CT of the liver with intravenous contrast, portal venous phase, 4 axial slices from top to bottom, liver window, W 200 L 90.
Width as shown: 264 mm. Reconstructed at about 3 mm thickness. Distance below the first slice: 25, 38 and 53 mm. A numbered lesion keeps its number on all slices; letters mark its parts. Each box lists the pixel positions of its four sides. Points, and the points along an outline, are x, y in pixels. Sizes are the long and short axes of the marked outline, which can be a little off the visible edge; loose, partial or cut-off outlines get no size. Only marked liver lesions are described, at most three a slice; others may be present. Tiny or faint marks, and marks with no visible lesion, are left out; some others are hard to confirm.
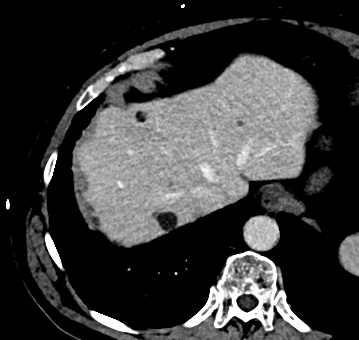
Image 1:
This slice shows three marked liver lesions. (1) 18 by 14 mm hypoattenuating focal lesion in the right hepatic lobe, subcapsular, within left=154, top=212, right=176, bottom=230. (2) 9 mm hypoattenuating lesion in the liver, within left=135, top=111, right=146, bottom=121. (3) Hypoattenuating focal lesion, 4 mm, in the left liver lobe, within left=238, top=122, right=241, bottom=125. At this size, lesions 2 and 3 are too small to characterize. Lesion 1 measures about 5 HU against about 110 HU in the liver around it. It is well defined.
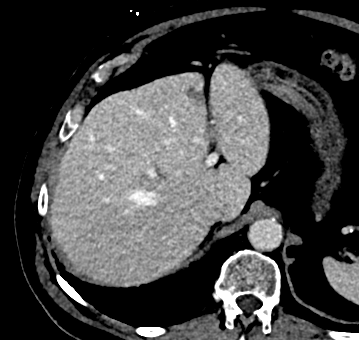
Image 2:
(4) There is a hypoattenuating lesion in the left lobe. It lies at (190, 92).
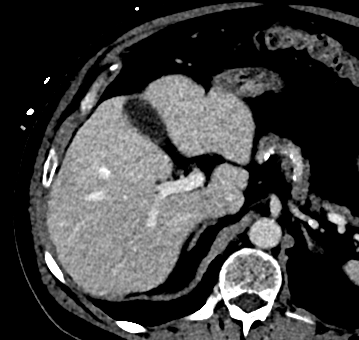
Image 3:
No focal liver lesion is marked on this slice. Liver attenuation is about 110 HU.
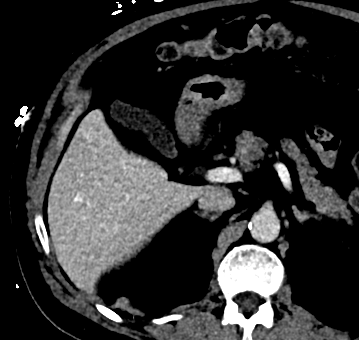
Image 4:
No focal liver lesion is marked on this slice. Liver attenuation is about 110 HU.
Impression: These slices show four marked liver lesions in both lobes. The largest is 1.9 x 1.6 x 1.4 cm in extent (transverse x anteroposterior x craniocaudal), about 2.2 mL.